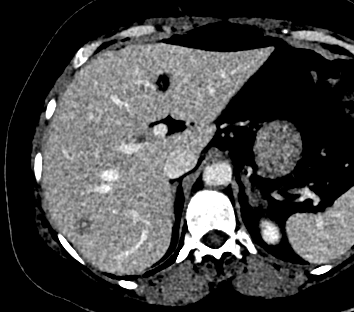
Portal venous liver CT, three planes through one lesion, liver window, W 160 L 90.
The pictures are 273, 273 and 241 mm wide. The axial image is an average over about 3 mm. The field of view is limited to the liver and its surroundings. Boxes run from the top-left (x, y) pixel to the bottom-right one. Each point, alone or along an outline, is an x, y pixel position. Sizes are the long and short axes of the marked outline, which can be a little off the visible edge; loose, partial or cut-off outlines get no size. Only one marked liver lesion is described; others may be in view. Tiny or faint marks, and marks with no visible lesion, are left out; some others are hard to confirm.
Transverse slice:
This slice shows a round hypoattenuating focal lesion in the right lobe, toward the back, about 14 by 13 mm. Its attenuation is about 75 HU; the adjacent liver is about 100 HU. Position: (75, 217) to (91, 234).
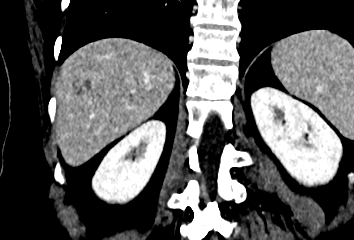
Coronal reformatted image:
15 by 10 mm. Position: (74, 79) to (91, 95).
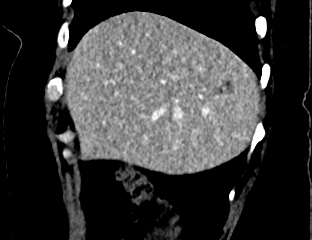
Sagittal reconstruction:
14 by 11 mm. It lies within (217, 80) to (233, 94).
IMPRESSION: The lesion has a longest axial diameter of 14 mm over all slices, spans 13 mm from top to bottom and holds about 1.1 mL.